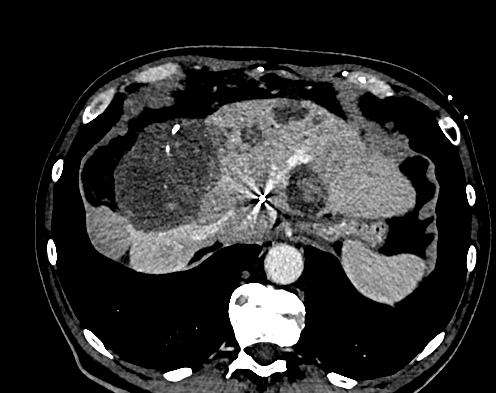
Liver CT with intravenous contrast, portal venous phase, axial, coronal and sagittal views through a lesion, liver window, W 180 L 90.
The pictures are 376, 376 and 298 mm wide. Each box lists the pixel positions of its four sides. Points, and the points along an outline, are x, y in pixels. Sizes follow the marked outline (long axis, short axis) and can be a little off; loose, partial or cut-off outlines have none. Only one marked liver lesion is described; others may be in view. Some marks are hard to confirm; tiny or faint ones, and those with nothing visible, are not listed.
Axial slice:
A hypoattenuating lesion is seen in the left lobe; it measures about 39 x 31 mm on this slice. It measures about 50 HU against about 100 HU in the liver around it. It is partially enhancing, ranging from about 20 to 85 HU. It lies within left=286, top=164, right=327, bottom=213.
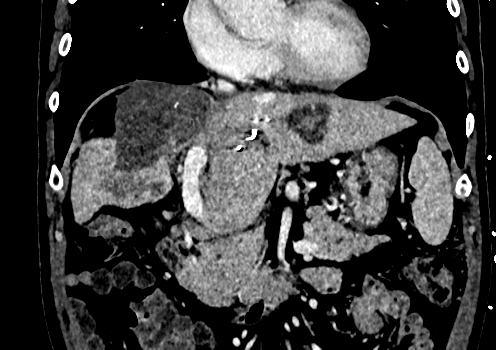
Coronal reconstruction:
35 x 34 mm. Location on the image: left=286, top=102, right=329, bottom=144.
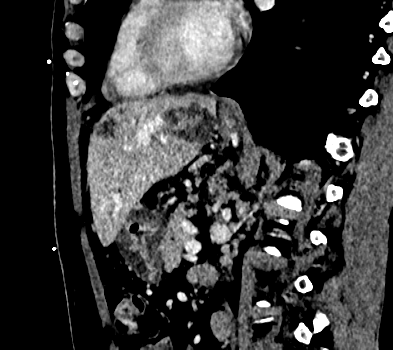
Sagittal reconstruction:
38 x 32 mm. Position: left=165, top=102, right=213, bottom=142.
Conclusion: The lesion is 3.3 x 3.8 x 3.3 cm in extent (transverse x anteroposterior x craniocaudal), about 18 mL.